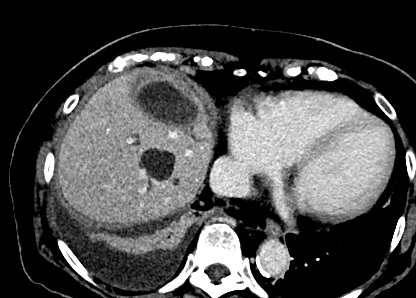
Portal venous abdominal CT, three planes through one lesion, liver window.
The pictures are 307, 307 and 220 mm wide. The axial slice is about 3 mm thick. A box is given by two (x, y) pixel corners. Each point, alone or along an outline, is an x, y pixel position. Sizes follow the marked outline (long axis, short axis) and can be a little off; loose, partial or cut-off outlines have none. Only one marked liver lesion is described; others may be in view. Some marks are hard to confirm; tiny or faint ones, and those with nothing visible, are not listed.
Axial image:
There is a round hypoattenuating focal lesion in the liver, measuring about 2.6 x 2.3 cm. It measures about 10 HU against about 90 HU in the liver around it. It is well defined. Position: (141, 149)-(173, 179).
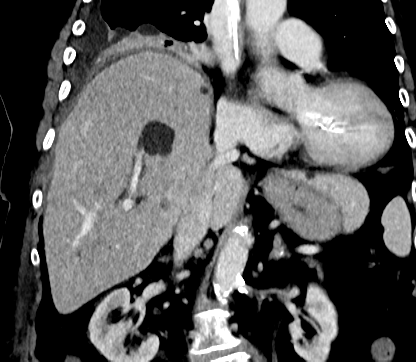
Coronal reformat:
2.8 x 2.5 cm. Its bounding box is (141, 121)-(173, 155).
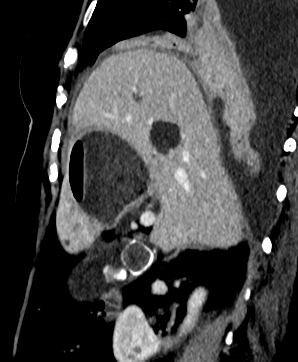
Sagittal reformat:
2.5 x 2.2 cm. Location on the image: (150, 121)-(179, 153).
IMPRESSION: The lesion spans 25 mm transverse, 23 mm anteroposterior and 26 mm craniocaudal, volume about 7.2 mL.